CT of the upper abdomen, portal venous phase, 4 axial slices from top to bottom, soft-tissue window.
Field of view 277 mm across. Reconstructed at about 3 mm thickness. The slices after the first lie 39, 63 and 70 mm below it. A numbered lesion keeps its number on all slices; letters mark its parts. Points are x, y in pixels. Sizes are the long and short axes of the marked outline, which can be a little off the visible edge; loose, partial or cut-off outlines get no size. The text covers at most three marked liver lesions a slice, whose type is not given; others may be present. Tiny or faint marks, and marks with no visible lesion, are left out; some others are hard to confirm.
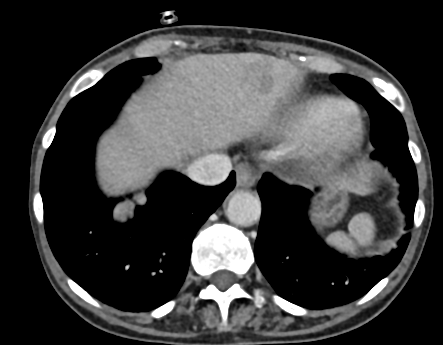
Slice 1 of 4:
(1) This slice shows a rounded hypoattenuating focal lesion in the left lobe, about 22 x 21 mm. It measures about 85 HU against about 105 HU in the liver around it.
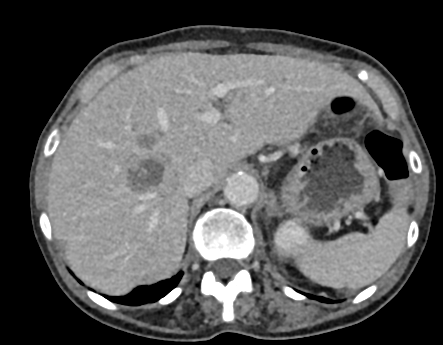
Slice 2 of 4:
One marked liver lesion appears as two separate parts on this slice. (2a) 29 x 21 mm ovoid hypoattenuating part mainly in the right lobe, at (145, 174). (2b) Hypoattenuating, poorly enhancing part, 13 x 10 mm, in the liver, at (145, 141). Part 2a's attenuation is about 40 HU; the adjacent liver is about 100 HU. It is partially enhancing, ranging from about 20 to 75 HU.
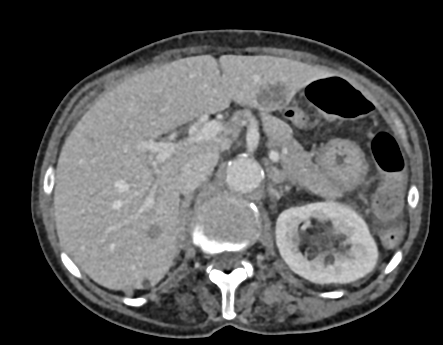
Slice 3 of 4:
This slice shows at least three marked liver lesions. (3) Hypoattenuating, poorly enhancing focal lesion, 21 x 15 mm, in the left liver lobe, at (271, 95). (4) Round hypoattenuating lesion, 10 x 8 mm, in the right lobe, toward the back, at (154, 231). (5) Hypoattenuating focal lesion, in the right lobe, toward the back, at (146, 282). It is larger on the slices below. Lesion 3 is hypoattenuating to the liver parenchyma by about 55 HU (50 versus 105 HU).
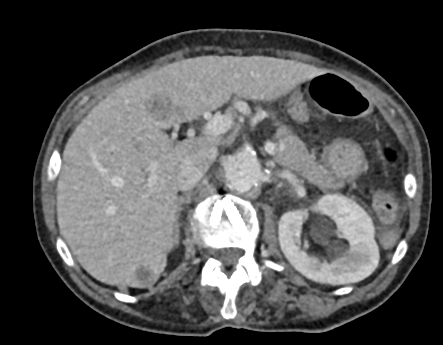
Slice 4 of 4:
Three marked liver lesions are seen on this slice. (6) Ovoid hypoattenuating focal lesion, 22 x 16 mm, in the liver, at (160, 107). (5) 12 x 11 mm poorly enhancing, hypoattenuating lesion in the right lobe, posteriorly, at (143, 275). (7) Hypoattenuating lesion in the right hepatic lobe, at (137, 146). It is larger on the slices below. Lesion 6 measures about 70 HU against about 105 HU in the liver around it.
Conclusion: Seven marked liver lesions are seen on these slices in both lobes.